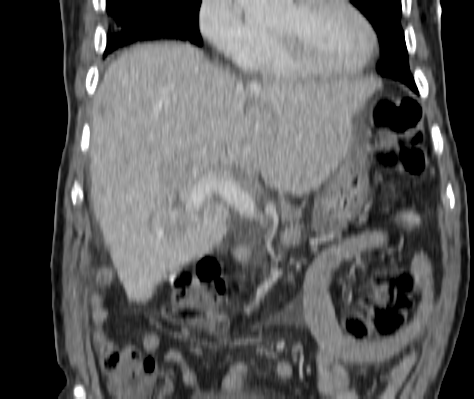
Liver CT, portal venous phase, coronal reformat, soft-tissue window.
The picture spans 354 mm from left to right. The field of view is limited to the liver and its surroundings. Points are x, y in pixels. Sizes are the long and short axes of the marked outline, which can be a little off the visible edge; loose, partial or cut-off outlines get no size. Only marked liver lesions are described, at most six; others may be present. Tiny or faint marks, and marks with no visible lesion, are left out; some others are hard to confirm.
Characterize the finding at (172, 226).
Hypoattenuating focal lesion in the liver. Its attenuation is about 85 HU; the adjacent liver is about 105 HU.
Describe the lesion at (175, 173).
Hypoattenuating mass in the liver. It is hypoattenuating to the liver parenchyma by about 20 HU (85 versus 105 HU).
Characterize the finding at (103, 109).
Hypoattenuating lesion in the right liver lobe, about 8 mm.